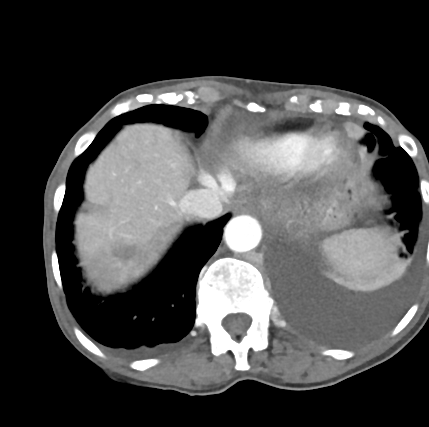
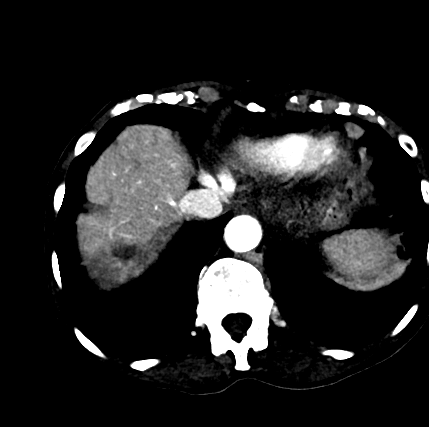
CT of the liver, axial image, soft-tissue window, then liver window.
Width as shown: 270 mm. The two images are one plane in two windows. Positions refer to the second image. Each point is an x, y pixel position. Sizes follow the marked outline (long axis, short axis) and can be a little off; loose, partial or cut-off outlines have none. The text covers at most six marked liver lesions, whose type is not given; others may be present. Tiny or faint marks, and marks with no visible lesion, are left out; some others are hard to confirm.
{"findings": "Ovoid hypoattenuating focal lesion in the right hepatic lobe. This slice passes near its upper end.", "appearance": "Its attenuation is about 65 HU; the adjacent liver is about 115 HU.", "position": "(123, 252).", "impression": "Ovoid hypoattenuating focal lesion in the right hepatic lobe on this slice."}